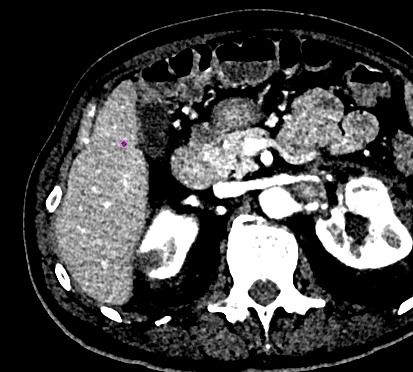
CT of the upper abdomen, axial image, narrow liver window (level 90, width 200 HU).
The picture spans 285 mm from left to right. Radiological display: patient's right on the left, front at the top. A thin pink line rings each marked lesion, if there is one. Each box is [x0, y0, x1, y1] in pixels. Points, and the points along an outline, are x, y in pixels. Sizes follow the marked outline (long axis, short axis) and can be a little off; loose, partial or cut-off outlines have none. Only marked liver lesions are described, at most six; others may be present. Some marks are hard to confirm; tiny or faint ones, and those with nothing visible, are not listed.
- Findings: There is a hypoattenuating lesion in the right hepatic lobe, measuring about 0.4 cm. It is too small to characterize.
- Impression: Hypoattenuating lesion, 4 mm, in the right hepatic lobe.